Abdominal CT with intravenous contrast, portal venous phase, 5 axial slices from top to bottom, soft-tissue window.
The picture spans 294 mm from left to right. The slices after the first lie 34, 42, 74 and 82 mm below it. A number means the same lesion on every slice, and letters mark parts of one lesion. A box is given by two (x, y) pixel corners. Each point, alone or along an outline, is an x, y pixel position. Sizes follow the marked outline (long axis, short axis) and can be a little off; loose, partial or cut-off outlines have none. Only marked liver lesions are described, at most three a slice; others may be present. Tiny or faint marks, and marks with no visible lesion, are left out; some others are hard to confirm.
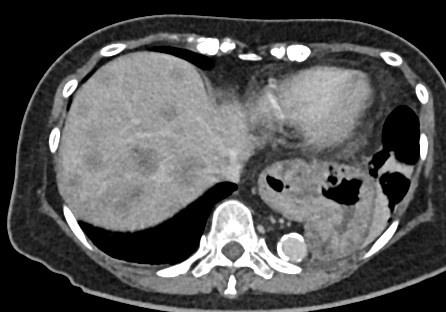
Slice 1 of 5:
At least nine marked liver lesions are seen on this slice. (1) Hypoattenuating lesion in the right liver lobe, at (123, 201). It is larger on the slices below. (2) 2.2 x 2.2 cm hypoattenuating focal lesion in the liver, within (172, 154)-(203, 186). (3) 2.2 x 1.9 cm round poorly enhancing, hypoattenuating lesion in the right liver lobe, within (130, 146)-(159, 175). Lesion 1 is hypoattenuating to the liver parenchyma by about 25 HU (65 versus 90 HU).
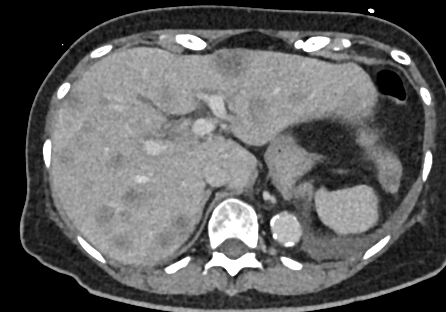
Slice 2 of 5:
This slice shows at least 11 marked areas, which belong to at least nine liver lesions. (1a) Hypoattenuating part in the right hepatic lobe, toward the back, 4.7 x 2.8 cm overall, outline (136, 184) (148, 187) (153, 196) (147, 206) (140, 210) (128, 223) (121, 225) (120, 227) (129, 231) (133, 237) (132, 246) (128, 250) (121, 251) (112, 245) (110, 232) (96, 223) (94, 214) (102, 206) (109, 206) (118, 211) (121, 208) (120, 197) (122, 193) (129, 186). (1b) 2.9 x 1.7 cm oval hypoattenuating part in the liver, within (154, 214)-(191, 249). (4) Hypoattenuating, poorly enhancing lesion, 2.6 x 2.0 cm, in the left hepatic lobe, within (212, 49)-(249, 79). Part 1a is hypoattenuating to the liver parenchyma by about 25 HU (75 versus 100 HU). It enhances unevenly, from about 45 to 100 HU.
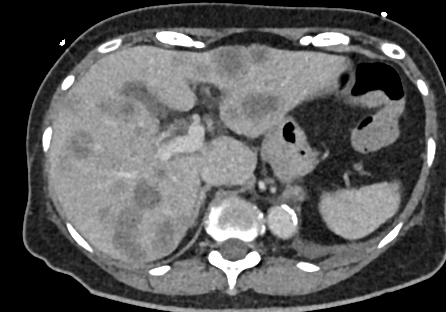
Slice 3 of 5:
This slice shows ten marked areas, which belong to eight liver lesions. (1a) Lobulated hypoattenuating part in the right hepatic lobe, posteriorly, at (124, 219). (5) Hypoattenuating lesion, in the right hepatic lobe, at (81, 146). (4) 3.7 x 2.3 cm ovoid hypoattenuating mass in the left lobe, within (212, 46)-(267, 79). Part 1a is hypoattenuating to the liver parenchyma by about 40 HU (60 versus 100 HU). It is partially enhancing, ranging from about 30 to 100 HU.
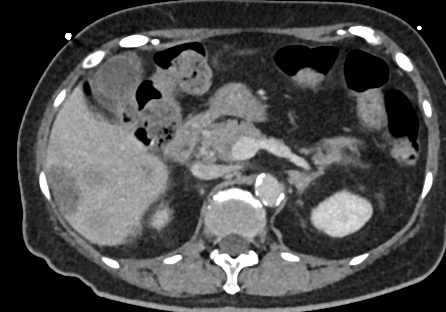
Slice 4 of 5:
This slice shows at least three marked areas, which belong to at least two liver lesions. (5a) 3.5 x 1.8 cm hypoattenuating, poorly enhancing part in the right liver lobe, within (46, 164)-(80, 214). (5b) Hypoattenuating part, 1.6 x 1.2 cm, in the right liver lobe, within (82, 168)-(104, 185). (6) Hypoattenuating focal lesion, 0.9 x 0.7 cm, in the right lobe, within (143, 166)-(153, 178). Part 5a's attenuation is about 40 HU; the adjacent liver is about 95 HU.
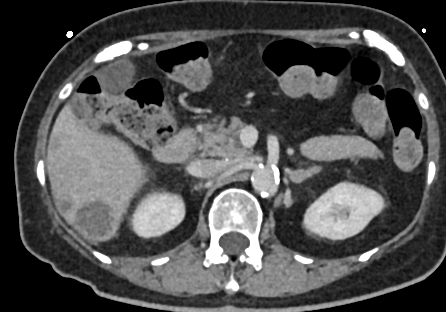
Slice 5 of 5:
Two marked liver lesions are seen on this slice. (5) Lobulated poorly enhancing, hypoattenuating lesion, 4.2 x 2.5 cm overall, in the right hepatic lobe, posteriorly, within (57, 194)-(115, 237). (7) Hypoattenuating focal lesion in the right liver lobe, at (54, 142). It is larger on the slices above. Lesion 5's attenuation is about 35 HU; the adjacent liver is about 90 HU. It could be a cluster of lesions or two adjacent lesions that have merged.
Impression: More than 15 liver lesions are marked in the scan in both lobes.